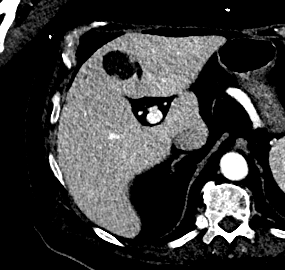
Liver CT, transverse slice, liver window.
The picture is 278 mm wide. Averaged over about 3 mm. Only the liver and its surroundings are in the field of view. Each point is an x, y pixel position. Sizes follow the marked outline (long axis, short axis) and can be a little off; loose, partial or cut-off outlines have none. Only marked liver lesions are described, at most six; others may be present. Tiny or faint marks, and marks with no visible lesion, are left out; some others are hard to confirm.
{"findings": "There is an ovoid hypoattenuating lesion mainly in the right lobe, measuring about 34 by 25 mm.", "appearance": "It is well circumscribed.", "impression": "Ovoid hypoattenuating lesion mainly in the right lobe, up to 3.4 cm here."}